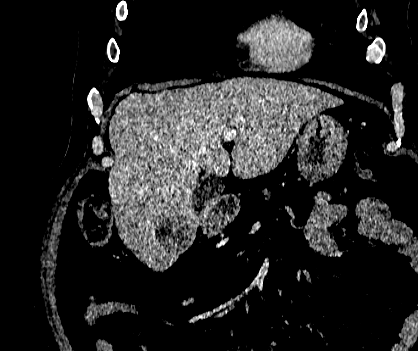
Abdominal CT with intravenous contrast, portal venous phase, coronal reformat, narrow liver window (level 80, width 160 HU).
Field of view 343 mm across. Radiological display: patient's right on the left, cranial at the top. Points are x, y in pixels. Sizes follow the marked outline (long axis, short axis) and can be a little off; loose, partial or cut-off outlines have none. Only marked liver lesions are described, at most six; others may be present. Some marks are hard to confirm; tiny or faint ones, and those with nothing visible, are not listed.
Findings: There is a rounded hypoattenuating lesion in the liver, measuring about 31 x 29 mm. Its attenuation is about 45 HU; the adjacent liver is about 80 HU. It enhances only in part, measuring from about 5 to 80 HU.
Impression: Rounded hypoattenuating lesion in the liver, up to 3.1 cm here.